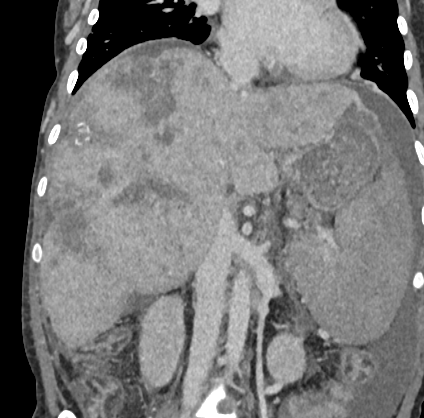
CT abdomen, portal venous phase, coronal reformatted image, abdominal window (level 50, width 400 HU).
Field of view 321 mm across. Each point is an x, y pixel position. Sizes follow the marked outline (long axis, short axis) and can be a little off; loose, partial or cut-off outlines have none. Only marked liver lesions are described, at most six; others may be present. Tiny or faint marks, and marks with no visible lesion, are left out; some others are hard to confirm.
This plane shows at least seven marked areas, which belong to at least three liver lesions. (1a) Lobulated hypoattenuating part in the right liver lobe, 78 by 54 mm overall, at (150, 81). (1b) Large lobulated hypoattenuating part in the right liver lobe, at (71, 210). (1c) Lobulated hypoattenuating, poorly enhancing part in the right hepatic lobe, at (143, 187). (1d) Part with heterogeneous contrast enhancement in the right liver lobe, at (84, 132). (1e) 16 by 13 mm hypoattenuating, poorly enhancing part in the right liver lobe, at (105, 175). (2) Hypoattenuating lesion in the liver, at (199, 77). Part 1a is hypoattenuating to the liver parenchyma by about 45 HU (55 versus 100 HU). It is partially enhancing, ranging from about 35 to 90 HU. It could be a cluster of lesions or two adjacent lesions that have merged.